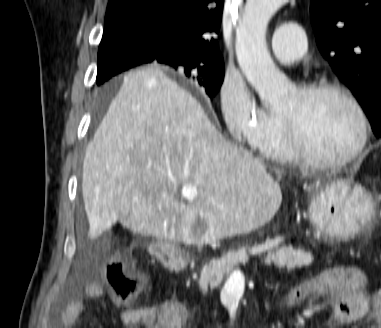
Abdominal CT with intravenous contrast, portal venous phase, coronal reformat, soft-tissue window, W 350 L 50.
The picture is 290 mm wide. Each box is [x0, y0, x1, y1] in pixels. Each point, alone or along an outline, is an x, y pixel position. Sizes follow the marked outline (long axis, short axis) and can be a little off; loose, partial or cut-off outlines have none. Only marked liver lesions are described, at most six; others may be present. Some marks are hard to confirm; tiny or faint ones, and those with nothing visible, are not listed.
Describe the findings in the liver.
Two marked liver lesions are seen on this plane. (1) Large lobulated lesion with heterogeneous contrast enhancement mostly in the right hepatic lobe, at (169, 147). (2) 18 x 13 mm ovoid hypoattenuating focal lesion in the liver, within [190, 215, 207, 238].
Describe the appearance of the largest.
Lesion 1 ranges from about 85 to 145 HU. Its outline is notched, as when neighboring lesions touch.